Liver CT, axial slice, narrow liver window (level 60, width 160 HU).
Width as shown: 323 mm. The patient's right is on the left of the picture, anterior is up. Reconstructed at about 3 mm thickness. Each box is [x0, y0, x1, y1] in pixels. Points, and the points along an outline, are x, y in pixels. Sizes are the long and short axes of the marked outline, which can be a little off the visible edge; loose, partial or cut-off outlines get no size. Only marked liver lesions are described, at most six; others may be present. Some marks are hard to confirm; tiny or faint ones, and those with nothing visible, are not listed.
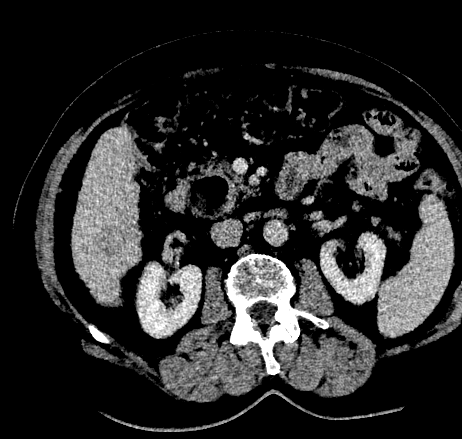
On this image: A faintly hypoattenuating lesion is seen in the right hepatic lobe; it measures about 21 x 20 mm on this slice. It measures about 70 HU against about 80 HU in the liver around it. Its edge follows 104,228 113,228 119,231 124,238 122,247 116,253 107,255 96,245 96,238.
IMPRESSION: Faintly hypoattenuating lesion in the right hepatic lobe, up to 2.1 cm here.